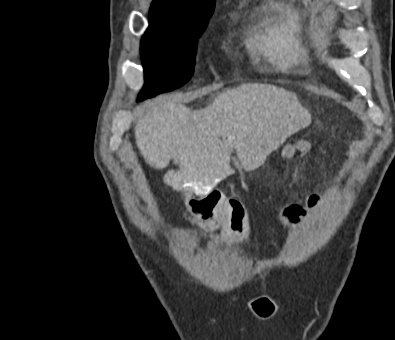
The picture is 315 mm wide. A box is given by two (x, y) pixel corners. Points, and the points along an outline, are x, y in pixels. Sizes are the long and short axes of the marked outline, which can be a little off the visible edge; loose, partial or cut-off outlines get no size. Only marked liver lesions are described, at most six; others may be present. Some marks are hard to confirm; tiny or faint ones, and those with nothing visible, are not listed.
Abdominal CT, coronal reconstruction, soft-tissue window.
Description: Hyperattenuating lesion in the left lobe, subcapsular. It measures about 145 HU against about 85 HU in the liver around it. Position: (203, 186).
Impression: Hyperattenuating lesion in the left lobe.